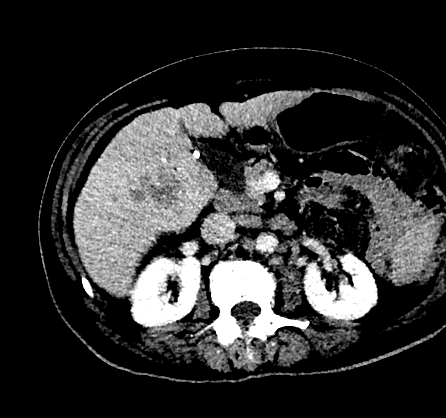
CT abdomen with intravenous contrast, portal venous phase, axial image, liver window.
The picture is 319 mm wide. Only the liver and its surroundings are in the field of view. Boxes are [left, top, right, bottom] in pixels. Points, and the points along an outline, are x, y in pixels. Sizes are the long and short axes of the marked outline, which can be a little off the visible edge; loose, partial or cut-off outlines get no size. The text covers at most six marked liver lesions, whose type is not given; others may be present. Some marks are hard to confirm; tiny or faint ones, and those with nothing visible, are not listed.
Findings: This slice shows a hypoattenuating lesion mainly in the right lobe, about 36 by 24 mm. It is hypoattenuating to the liver parenchyma by about 30 HU (80 versus 110 HU). Location on the image: [131, 174, 180, 208].
Summary: Hypoattenuating lesion mainly in the right lobe, up to 3.6 cm here.